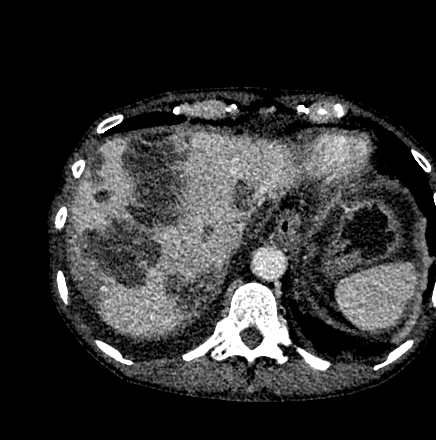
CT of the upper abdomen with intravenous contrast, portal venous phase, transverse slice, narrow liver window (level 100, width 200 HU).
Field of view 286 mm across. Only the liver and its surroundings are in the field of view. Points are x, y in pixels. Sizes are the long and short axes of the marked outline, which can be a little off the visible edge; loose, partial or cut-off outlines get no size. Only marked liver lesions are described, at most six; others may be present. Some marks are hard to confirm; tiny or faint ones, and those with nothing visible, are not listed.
On this image: This slice shows six marked areas, which belong to four liver lesions. (1a) Hypoattenuating part mainly in the right lobe, 106 by 53 mm overall, at (126, 249). (1b) Hypoattenuating part, 34 by 27 mm, in the liver, at (191, 294). (2) 21 by 17 mm hypoattenuating lesion in the liver, at (243, 193). (3a) 19 by 9 mm hypoattenuating, poorly enhancing part in the right liver lobe, toward the front, at (96, 162). (3b) Rounded poorly enhancing, hypoattenuating part, 11 by 9 mm, in the right liver lobe, at (102, 195). (4) Hypoattenuating lesion, in the liver, at (208, 230). Part 1a is hypoattenuating to the liver parenchyma by about 60 HU (55 versus 115 HU). It enhances only in part, measuring from about 25 to 95 HU. It could be a cluster of lesions or two adjacent lesions that have merged.
IMPRESSION: Multiple liver lesions, up to 10.6 cm here. All are hypoattenuating to the liver.